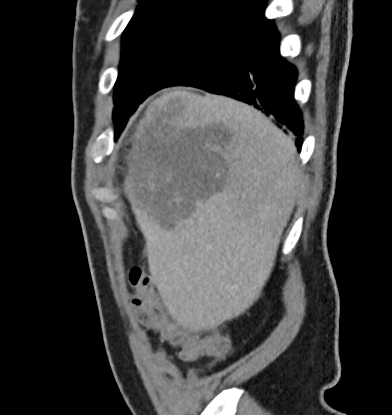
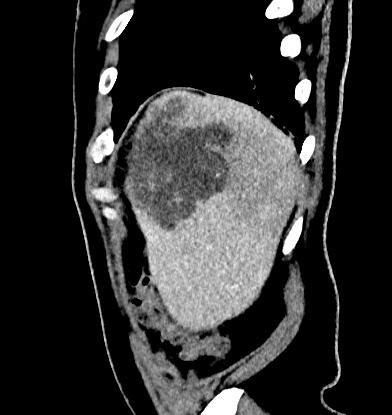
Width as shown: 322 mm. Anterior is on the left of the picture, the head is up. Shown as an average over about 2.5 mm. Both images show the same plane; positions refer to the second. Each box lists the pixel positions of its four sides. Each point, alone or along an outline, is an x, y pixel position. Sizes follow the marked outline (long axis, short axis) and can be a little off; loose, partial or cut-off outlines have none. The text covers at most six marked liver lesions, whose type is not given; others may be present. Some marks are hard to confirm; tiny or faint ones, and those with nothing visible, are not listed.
CT abdomen with intravenous contrast, portal venous phase, sagittal reformat, soft-tissue window, then liver window.
Findings: There is a large lobulated hypoattenuating, poorly enhancing lesion in the right hepatic lobe. It measures about 35 HU against about 85 HU in the liver around it. It could be a cluster of lesions or two adjacent lesions that have merged. It lies at (178, 166).
IMPRESSION: Large lobulated hypoattenuating, poorly enhancing lesion in the right hepatic lobe.